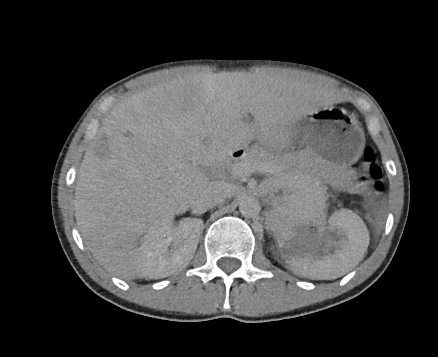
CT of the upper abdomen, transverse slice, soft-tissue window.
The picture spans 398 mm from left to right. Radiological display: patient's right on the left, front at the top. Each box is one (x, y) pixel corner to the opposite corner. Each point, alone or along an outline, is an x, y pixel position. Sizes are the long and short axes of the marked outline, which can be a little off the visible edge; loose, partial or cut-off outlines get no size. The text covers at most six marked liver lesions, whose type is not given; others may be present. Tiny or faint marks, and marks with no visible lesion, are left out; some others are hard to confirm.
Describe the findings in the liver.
This slice shows at least two marked liver lesions. (1) Oval hypoattenuating focal lesion, 2.3 x 1.6 cm, in the right liver lobe, outline 102,134 106,135 110,140 110,153 108,156 100,158 94,153 93,147 95,140. (2) 0.9 cm hypoattenuating lesion in the left lobe, outline 205,137 208,137 210,139 210,143 207,145 205,145 201,142.
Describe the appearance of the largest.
Lesion 1 measures about 55 HU against about 80 HU in the liver around it.